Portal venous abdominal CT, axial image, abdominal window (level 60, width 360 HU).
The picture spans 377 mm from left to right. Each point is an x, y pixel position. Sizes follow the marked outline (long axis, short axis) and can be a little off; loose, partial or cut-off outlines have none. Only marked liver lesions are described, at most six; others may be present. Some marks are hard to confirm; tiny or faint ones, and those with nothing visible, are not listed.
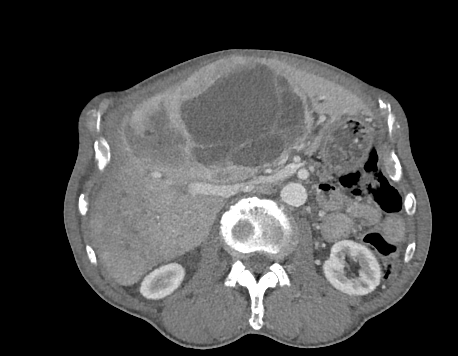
FINDINGS: One marked liver lesion appears as two separate parts on this slice. (1a) Hypoattenuating part, 104 x 89 mm, mainly in the left lobe, at (248, 117). (1b) Hypoattenuating, poorly enhancing part, mainly in the right lobe, at (154, 140). Part 1a measures about 30 HU against about 90 HU in the liver around it. Its margin is well defined.